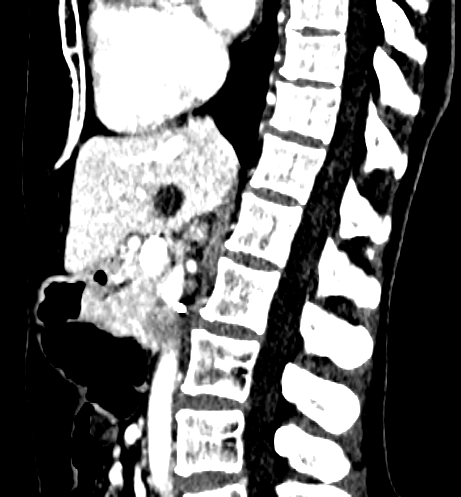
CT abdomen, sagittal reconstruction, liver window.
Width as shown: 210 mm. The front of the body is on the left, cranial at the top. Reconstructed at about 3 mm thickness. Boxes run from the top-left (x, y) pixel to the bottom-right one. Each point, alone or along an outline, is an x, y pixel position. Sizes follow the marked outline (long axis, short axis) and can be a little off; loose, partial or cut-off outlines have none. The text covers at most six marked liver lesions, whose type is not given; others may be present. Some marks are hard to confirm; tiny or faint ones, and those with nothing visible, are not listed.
There is a hypoattenuating focal lesion in the liver, measuring about 1.7 x 1.4 cm. It is hypoattenuating to the liver parenchyma by about 145 HU (50 versus 195 HU). Outline: 161,185 177,185 182,191 182,204 174,217 157,217 154,214 152,198 156,189.